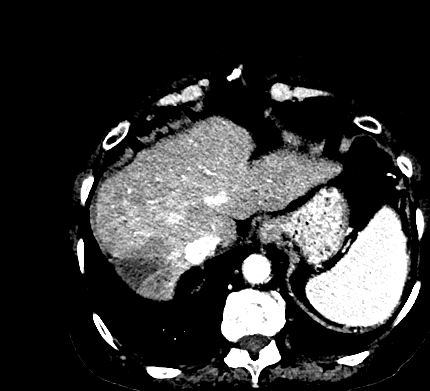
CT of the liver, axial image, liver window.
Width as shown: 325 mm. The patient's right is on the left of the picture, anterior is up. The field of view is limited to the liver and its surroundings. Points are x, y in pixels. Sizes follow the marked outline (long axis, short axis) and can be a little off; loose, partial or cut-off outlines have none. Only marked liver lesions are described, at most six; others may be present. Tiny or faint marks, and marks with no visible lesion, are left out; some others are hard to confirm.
- Findings: A hypoattenuating lesion is seen in the right hepatic lobe.
- Appearance: Its attenuation is about 20 HU; the adjacent liver is about 60 HU.
- Position: It lies at (136, 270).
- Impression: Hypoattenuating lesion in the right hepatic lobe on this slice.